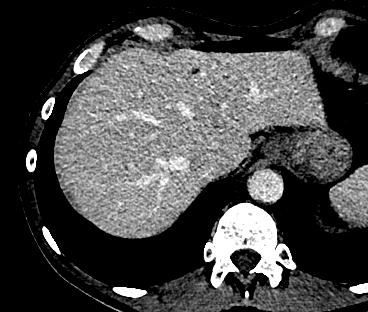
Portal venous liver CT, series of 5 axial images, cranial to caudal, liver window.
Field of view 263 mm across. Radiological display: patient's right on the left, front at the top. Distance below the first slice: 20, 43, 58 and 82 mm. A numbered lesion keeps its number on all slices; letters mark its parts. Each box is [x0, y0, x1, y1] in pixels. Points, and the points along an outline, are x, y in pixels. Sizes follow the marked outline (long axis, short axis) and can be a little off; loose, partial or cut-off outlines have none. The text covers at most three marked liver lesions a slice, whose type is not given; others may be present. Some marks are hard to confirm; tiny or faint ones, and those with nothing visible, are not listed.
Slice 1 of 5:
(1) This slice shows a hypoattenuating focal lesion in the liver, about 6 mm. It is too small to characterize. It lies within [191, 68, 199, 73].
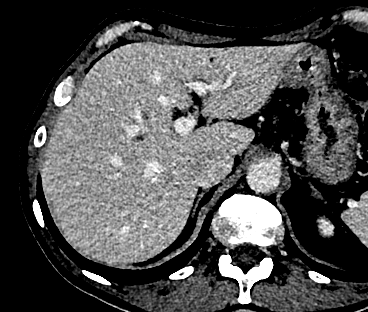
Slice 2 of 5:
(2) This slice shows a hypoattenuating lesion in the left hepatic lobe, about 4 mm. It is too small to characterize. It lies within [209, 57, 213, 61].
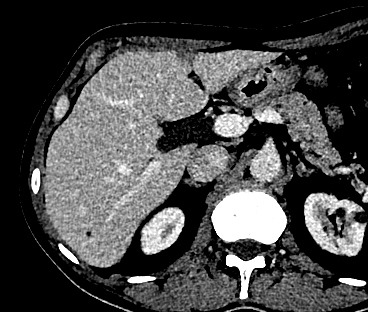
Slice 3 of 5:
(3) There is a hypoattenuating lesion in the right hepatic lobe, toward the back, measuring about 4 mm. At this size it is too small to characterize. Its bounding box is [86, 231, 91, 236].
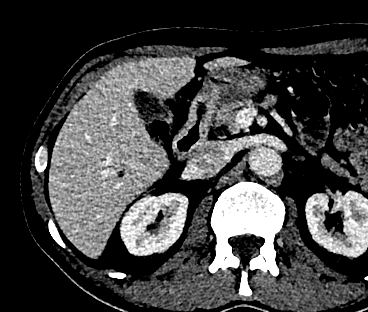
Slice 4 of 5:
(4) This slice shows a hypoattenuating focal lesion in the right hepatic lobe, about 6 mm. It is too small to characterize. Location on the image: [117, 170, 124, 177].
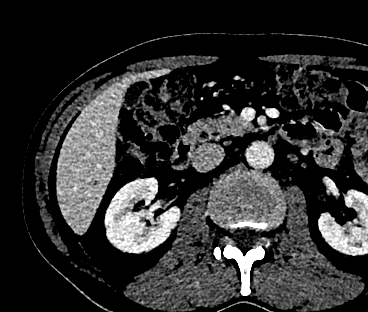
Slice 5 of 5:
(5) There is a hypoattenuating lesion in the right hepatic lobe, measuring about 3 mm. It is too small to characterize. It lies within [93, 181, 96, 184].
Impression: Five marked liver lesions are seen on these slices in both lobes.